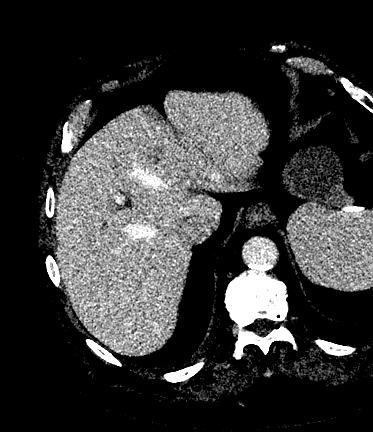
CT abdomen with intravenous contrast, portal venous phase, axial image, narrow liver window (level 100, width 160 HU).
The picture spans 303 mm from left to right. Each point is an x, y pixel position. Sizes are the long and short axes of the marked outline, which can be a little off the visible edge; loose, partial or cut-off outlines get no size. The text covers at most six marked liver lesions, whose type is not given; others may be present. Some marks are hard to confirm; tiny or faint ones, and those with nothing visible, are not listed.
FINDINGS: There is a hypoattenuating focal lesion in the liver, subcapsular. It is hypoattenuating to the liver parenchyma by about 35 HU (80 versus 115 HU). Position: (149, 111).
Summary: Hypoattenuating focal lesion in the liver.